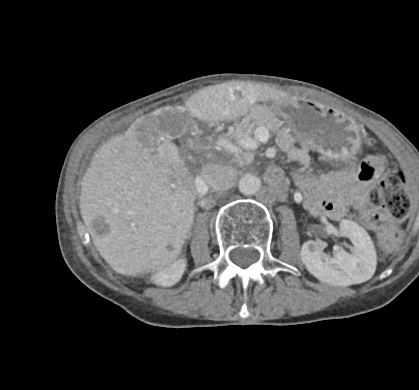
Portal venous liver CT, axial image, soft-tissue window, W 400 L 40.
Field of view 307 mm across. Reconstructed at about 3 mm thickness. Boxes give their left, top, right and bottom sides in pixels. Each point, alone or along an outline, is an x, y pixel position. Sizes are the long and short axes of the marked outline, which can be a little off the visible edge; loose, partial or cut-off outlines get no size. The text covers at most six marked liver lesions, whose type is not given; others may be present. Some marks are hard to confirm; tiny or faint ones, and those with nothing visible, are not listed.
On this image: Four focal liver lesions are marked on this slice. (1) Poorly enhancing, hypoattenuating lesion, in the liver, at (152, 130). (2) Round hypoattenuating, poorly enhancing lesion, 16 by 14 mm, in the right lobe, within left=90, top=215, right=109, bottom=235. (3) Hypoattenuating lesion, 7 mm, in the left hepatic lobe, within left=234, top=90, right=242, bottom=98. (4) Hypoattenuating focal lesion, 5 mm, in the right liver lobe, toward the back, within left=167, top=245, right=172, bottom=250. At this size, lesion 4 is too small to characterize. Lesion 1's attenuation is about 55 HU; the adjacent liver is about 95 HU.
Impression: Four liver lesions in both lobes on this slice. All are hypoattenuating to the liver.